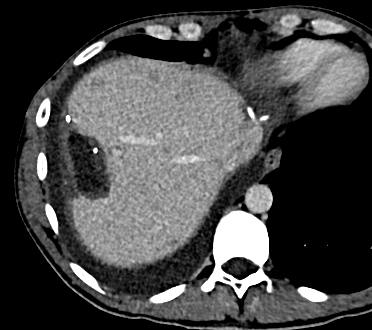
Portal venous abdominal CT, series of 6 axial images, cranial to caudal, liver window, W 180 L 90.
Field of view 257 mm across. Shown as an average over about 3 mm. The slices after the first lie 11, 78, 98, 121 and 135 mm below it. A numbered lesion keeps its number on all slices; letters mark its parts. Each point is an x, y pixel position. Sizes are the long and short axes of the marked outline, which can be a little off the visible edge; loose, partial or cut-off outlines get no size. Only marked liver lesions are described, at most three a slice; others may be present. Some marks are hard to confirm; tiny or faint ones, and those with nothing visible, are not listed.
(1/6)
(1) A hypoattenuating lesion is seen in the right lobe, toward the back; it measures about 4 mm on this slice. It is too small to characterize. It lies at (174, 242).
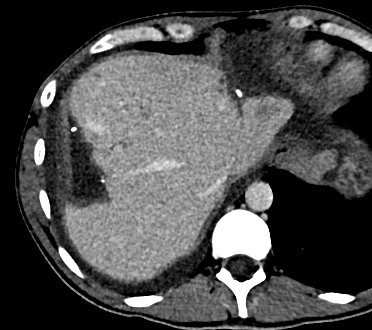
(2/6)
At least two marked liver lesions are seen on this slice. (2) Oval faintly hypoattenuating lesion, 19 x 14 mm, in the left hepatic lobe, at (266, 109). (3) Hypoattenuating lesion in the liver, at (146, 114). Lesion 2 is hypoattenuating to the liver parenchyma by about 15 HU (85 versus 100 HU).
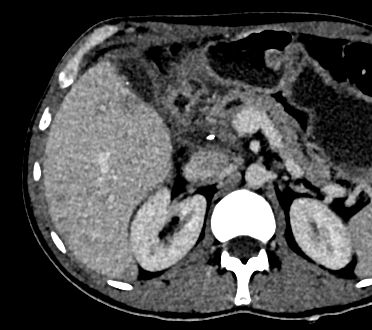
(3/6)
(4) A hypoattenuating lesion is seen in the right lobe, toward the front. It measures about 85 HU against about 105 HU in the liver around it. It lies at (130, 103).
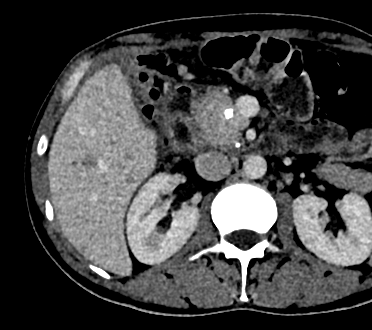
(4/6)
(5) Round hypoattenuating focal lesion in the right liver lobe, about 12 x 10 mm. It is hypoattenuating to the liver parenchyma by about 30 HU (80 versus 110 HU). Position: (89, 161).
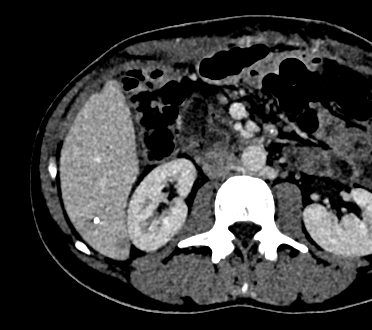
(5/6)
(6) Rounded hypoattenuating focal lesion in the right hepatic lobe, toward the back, about 10 x 8 mm. Its attenuation is about 80 HU; the adjacent liver is about 110 HU. Location on the image: (122, 244).
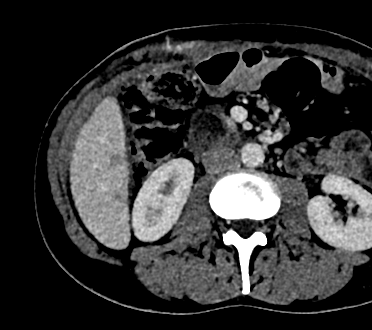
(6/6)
This slice shows two marked liver lesions. (7) Hypoattenuating lesion, 9 mm, in the right lobe, at (115, 159). (8) 6 mm hypoattenuating lesion in the right liver lobe, at (118, 197). At this size, both are too small to characterize.
Conclusion: More than 15 liver lesions are marked in the scan in both lobes.